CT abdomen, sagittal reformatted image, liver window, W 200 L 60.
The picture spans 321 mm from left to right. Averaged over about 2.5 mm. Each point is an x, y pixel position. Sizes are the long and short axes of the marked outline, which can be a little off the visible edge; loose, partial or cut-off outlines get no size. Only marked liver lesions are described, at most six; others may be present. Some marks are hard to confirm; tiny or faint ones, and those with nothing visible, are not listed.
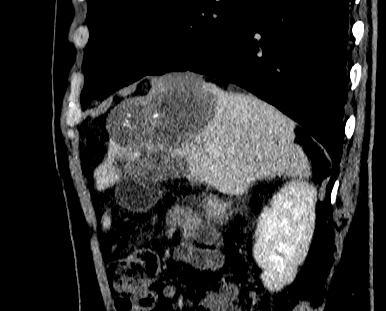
{"findings": "There is a lobulated hypoattenuating lesion mainly in the right lobe, subcapsular, measuring about 10.5 x 7.9 cm overall.", "appearance": "It measures about 40 HU against about 80 HU in the liver around it. It could be a cluster of lesions or two adjacent lesions that have merged.", "impression": "Lobulated hypoattenuating lesion, 10.5 cm, mainly in the right lobe."}